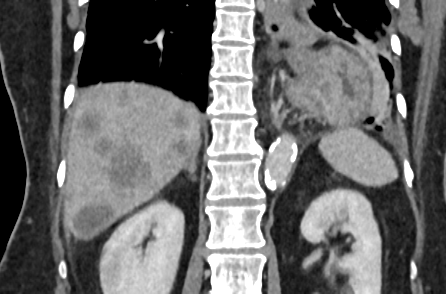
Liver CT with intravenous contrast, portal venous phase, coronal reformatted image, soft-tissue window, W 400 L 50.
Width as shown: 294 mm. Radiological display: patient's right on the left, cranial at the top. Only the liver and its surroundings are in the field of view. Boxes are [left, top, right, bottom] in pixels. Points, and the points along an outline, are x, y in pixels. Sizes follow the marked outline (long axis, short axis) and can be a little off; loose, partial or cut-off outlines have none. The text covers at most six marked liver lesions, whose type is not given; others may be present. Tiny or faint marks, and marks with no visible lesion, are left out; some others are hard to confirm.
This plane shows five marked areas, which belong to two liver lesions. (1a) Large lobulated hypoattenuating part in the right liver lobe, at (125, 165). (2) Oval hypoattenuating, poorly enhancing mass lesion, 30 x 20 mm, in the right hepatic lobe, within [72, 203, 114, 237]. (1b) 13 x 12 mm round hypoattenuating, poorly enhancing part in the liver, within [170, 138, 188, 155]. (1c) 10 x 9 mm round hypoattenuating, poorly enhancing part in the liver, within [173, 114, 186, 126]. (1d) Hypoattenuating part, 9 mm, in the right liver lobe, within [118, 89, 129, 102]. Part 1a measures about 60 HU against about 100 HU in the liver around it. It is partially enhancing, ranging from about 35 to 90 HU. It could be a cluster of lesions or two adjacent lesions that have merged.